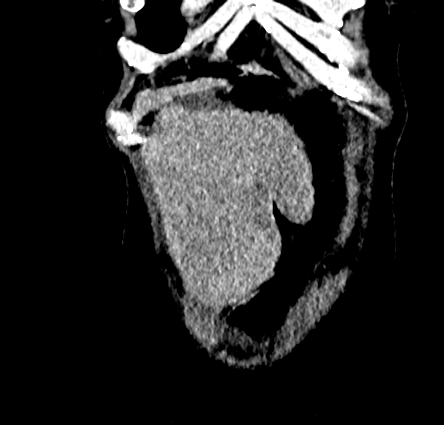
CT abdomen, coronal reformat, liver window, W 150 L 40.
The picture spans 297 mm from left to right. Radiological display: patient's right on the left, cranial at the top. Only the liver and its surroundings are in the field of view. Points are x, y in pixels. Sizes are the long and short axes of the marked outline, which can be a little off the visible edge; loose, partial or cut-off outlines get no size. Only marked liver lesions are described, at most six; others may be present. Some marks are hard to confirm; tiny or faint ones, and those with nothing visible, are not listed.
Findings: Faintly hypoattenuating lesion in the left liver lobe. It is hypoattenuating to the liver parenchyma by about 10 HU (35 versus 45 HU). It may consist of adjoining lesions. Location on the image: (259, 193).
Impression: Faintly hypoattenuating lesion in the left liver lobe.